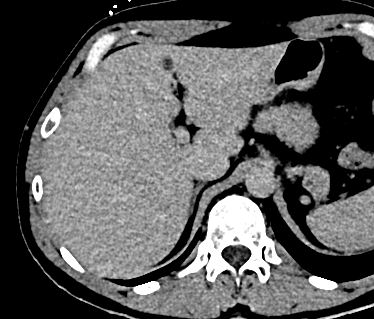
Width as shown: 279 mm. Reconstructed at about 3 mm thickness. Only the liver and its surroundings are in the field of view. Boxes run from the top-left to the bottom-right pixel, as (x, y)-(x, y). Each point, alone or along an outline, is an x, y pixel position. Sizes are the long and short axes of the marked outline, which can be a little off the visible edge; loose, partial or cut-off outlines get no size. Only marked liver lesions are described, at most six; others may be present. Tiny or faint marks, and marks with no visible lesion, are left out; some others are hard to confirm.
Abdominal CT, axial image, narrow liver window (level 60, width 150 HU).
- Findings: This slice shows a hypoattenuating lesion in the liver, about 9 by 7 mm.
- Position: (165, 58) (169, 58) (171, 60) (171, 67) (168, 69) (165, 69) (163, 65) (163, 60).
- Impression: Hypoattenuating lesion in the liver, 9 mm on this slice.